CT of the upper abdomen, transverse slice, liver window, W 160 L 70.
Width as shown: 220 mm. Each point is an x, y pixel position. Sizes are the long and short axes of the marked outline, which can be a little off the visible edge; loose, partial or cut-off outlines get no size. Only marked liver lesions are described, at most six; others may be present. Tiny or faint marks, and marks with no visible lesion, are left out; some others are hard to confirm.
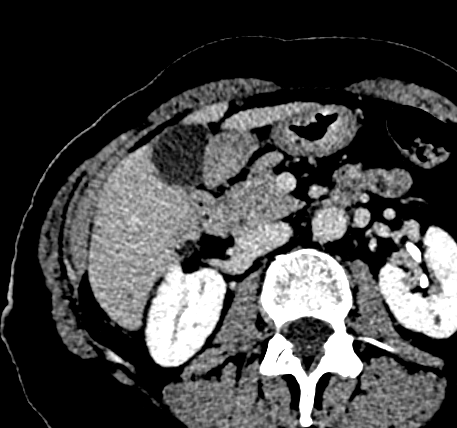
- Findings: Hypoattenuating lesion in the right hepatic lobe. It is larger on the slices above.
- Position: It lies at (184, 245).
- Impression: Hypoattenuating lesion in the right hepatic lobe on this slice.